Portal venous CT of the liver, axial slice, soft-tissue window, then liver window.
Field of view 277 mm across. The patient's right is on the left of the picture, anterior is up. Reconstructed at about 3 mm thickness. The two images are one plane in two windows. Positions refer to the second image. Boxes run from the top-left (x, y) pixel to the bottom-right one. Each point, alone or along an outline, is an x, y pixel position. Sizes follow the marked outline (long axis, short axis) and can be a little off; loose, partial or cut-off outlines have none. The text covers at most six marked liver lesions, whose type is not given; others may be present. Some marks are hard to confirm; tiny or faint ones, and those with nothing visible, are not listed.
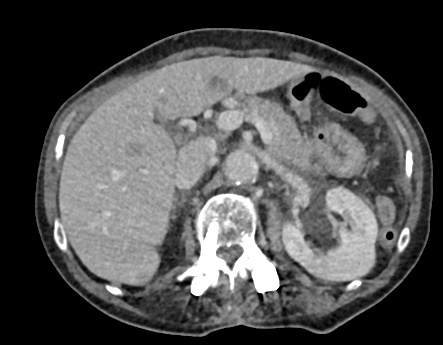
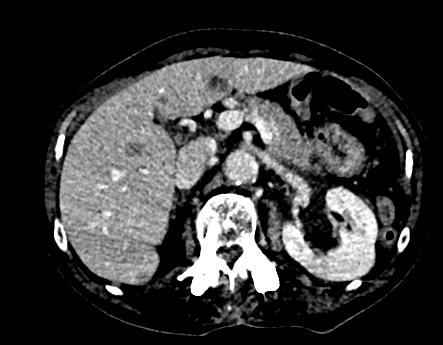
FINDINGS: Two focal liver lesions are marked on this slice. (1) 13 by 10 mm poorly enhancing, hypoattenuating focal lesion in the left liver lobe, outline 213,75 225,79 227,83 225,90 214,91 209,88 208,80. (2) Hypoattenuating lesion, 10 by 8 mm, in the right hepatic lobe, outline 131,143 142,145 142,151 140,154 136,155 129,152 128,147. Lesion 1 measures about 55 HU against about 100 HU in the liver around it.
IMPRESSION: Two liver lesions in both lobes, the largest 1.3 cm on this slice.